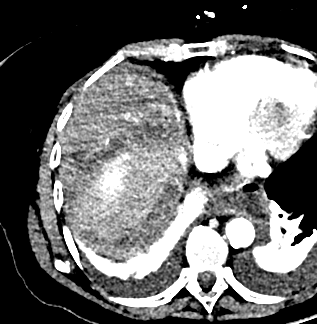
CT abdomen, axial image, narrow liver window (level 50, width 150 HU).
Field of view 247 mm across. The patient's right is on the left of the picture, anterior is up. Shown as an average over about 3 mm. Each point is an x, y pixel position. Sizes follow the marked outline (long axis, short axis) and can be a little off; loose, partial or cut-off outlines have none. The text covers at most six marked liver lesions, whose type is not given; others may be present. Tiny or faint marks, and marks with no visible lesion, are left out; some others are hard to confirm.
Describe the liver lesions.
This slice shows a large heterogeneous lesion mostly in the right hepatic lobe.
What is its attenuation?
It is heterogeneous, ranging from about 35 to 125 HU.
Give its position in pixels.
It lies at (123, 194).